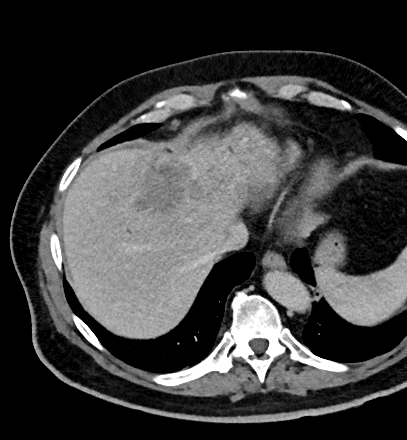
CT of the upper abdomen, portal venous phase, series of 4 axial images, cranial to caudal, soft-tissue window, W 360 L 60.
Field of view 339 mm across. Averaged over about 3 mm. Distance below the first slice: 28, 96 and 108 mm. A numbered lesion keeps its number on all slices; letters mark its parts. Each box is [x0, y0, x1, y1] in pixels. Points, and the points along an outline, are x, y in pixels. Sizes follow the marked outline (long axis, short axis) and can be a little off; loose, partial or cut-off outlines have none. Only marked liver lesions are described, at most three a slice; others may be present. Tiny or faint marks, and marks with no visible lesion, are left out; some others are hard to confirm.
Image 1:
(1) There is a large hypoattenuating lesion in the liver. This slice passes near its upper end. It lies at (161, 188).
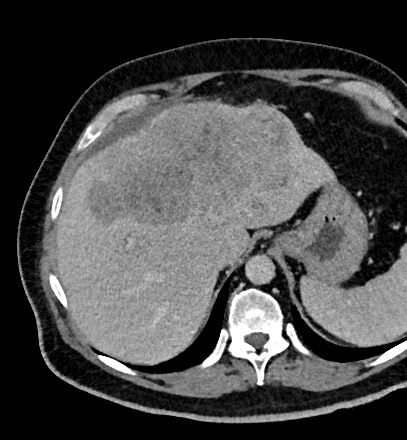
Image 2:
(1) Hypoattenuating mass lesion in the liver, about 18.1 x 8.7 cm. Its attenuation is about 70 HU; the adjacent liver is about 95 HU. Position: [87, 105, 293, 226].
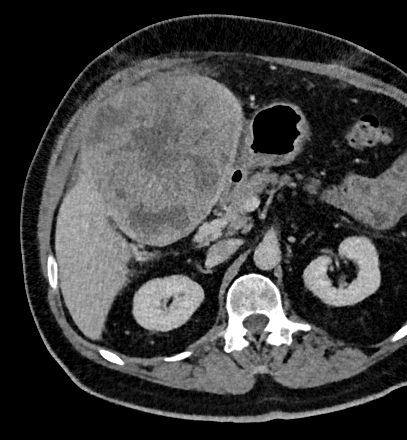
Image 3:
(1) There is a rounded hypoattenuating mass lesion in the liver, abutting the liver capsule, measuring about 14.8 x 12.8 cm. It is hypoattenuating to the liver parenchyma by about 40 HU (60 versus 100 HU). It is partially enhancing, ranging from about 20 to 90 HU. Its bounding box is [85, 76, 243, 244].
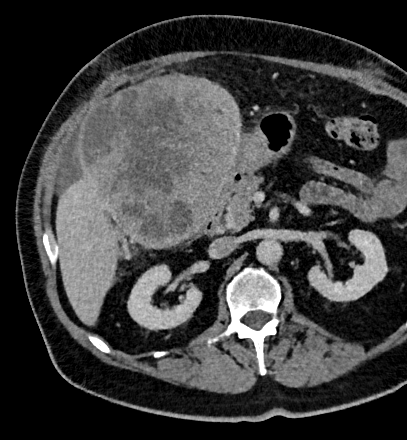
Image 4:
(1) This slice shows a round hypoattenuating mass in the liver, abutting the liver capsule, about 14.6 x 13.0 cm. It measures about 50 HU against about 100 HU in the liver around it. It enhances only in part, measuring from about 15 to 85 HU. Its bounding box is [80, 77, 236, 243].
Summary: One marked liver lesion is seen on these slices in both lobes.